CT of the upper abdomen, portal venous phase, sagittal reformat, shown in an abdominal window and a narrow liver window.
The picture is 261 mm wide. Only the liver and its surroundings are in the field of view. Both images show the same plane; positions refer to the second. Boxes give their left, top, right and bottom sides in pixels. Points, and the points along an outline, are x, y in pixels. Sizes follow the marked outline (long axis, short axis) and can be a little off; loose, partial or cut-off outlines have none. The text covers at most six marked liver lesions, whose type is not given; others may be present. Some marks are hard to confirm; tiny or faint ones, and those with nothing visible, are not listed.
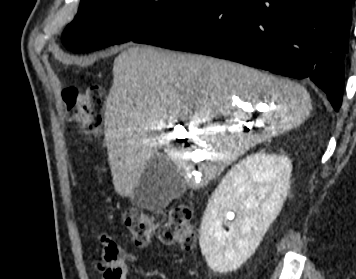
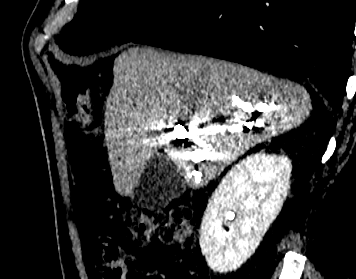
Faintly hypoattenuating lesion in the right lobe. Only its margin lies in this plane. It is hypoattenuating to the liver parenchyma by about 15 HU (65 versus 80 HU). It lies at (187, 92).